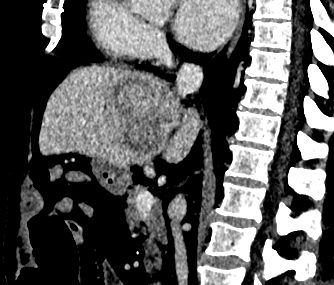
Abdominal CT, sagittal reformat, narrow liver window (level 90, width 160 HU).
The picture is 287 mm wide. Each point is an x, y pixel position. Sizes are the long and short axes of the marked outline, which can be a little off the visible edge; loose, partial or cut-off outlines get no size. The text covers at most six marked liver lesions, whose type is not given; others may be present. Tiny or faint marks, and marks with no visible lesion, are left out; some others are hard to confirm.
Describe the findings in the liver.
Slightly hypoattenuating lesion in the left hepatic lobe, about 71 by 44 mm.
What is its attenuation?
Its attenuation is about 85 HU; the adjacent liver is about 100 HU.